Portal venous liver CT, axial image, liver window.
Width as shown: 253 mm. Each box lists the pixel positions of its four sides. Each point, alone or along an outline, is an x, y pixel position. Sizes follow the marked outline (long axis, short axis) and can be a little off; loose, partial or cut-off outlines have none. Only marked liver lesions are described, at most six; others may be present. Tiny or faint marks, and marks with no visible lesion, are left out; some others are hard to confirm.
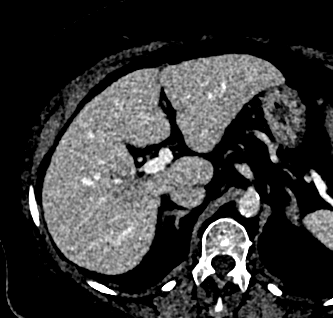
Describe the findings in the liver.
This slice shows a lobulated hypoattenuating lesion in the right lobe.
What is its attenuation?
Its attenuation is about 90 HU; the adjacent liver is about 110 HU. It could be a cluster of lesions or two adjacent lesions that have merged.
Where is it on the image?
Position: (128, 188).